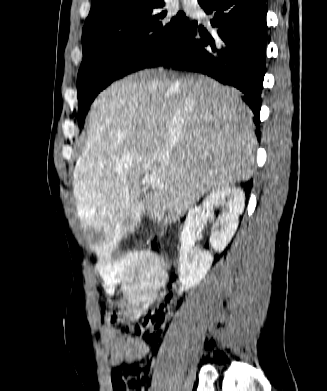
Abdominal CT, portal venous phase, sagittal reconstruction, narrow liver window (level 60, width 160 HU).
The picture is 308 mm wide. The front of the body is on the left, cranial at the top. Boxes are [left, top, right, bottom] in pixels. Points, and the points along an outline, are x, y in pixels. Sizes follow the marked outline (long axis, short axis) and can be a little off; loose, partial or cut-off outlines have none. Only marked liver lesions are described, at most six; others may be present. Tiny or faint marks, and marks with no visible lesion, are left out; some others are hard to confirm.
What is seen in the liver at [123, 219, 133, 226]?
Ovoid faintly hypoattenuating lesion in the liver, about 10 by 8 mm. Its attenuation is about 75 HU; the adjacent liver is about 90 HU.
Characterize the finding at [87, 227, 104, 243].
Hypoattenuating lesion in the liver, about 20 by 15 mm. It measures about 65 HU against about 100 HU in the liver around it.